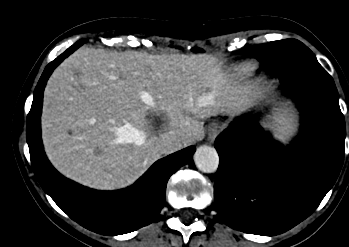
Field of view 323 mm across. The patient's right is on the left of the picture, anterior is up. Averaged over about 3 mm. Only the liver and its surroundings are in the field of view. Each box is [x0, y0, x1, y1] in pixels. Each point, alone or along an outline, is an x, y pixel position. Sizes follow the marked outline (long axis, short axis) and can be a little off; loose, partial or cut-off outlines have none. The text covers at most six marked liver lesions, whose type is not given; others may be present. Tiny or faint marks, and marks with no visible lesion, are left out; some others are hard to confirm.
CT of the upper abdomen, portal venous phase, transverse slice, narrow liver window (level 100, width 200 HU).
{"findings": "Four focal liver lesions are marked on this slice. (1) Hypoattenuating focal lesion, 2.7 x 2.5 cm, in the liver, outline 148,110 160,110 167,114 169,118 169,128 167,131 159,136 152,136 147,132 145,128 145,115. (2) Hypoattenuating lesion, 0.8 cm, in the right lobe, outline 96,148 99,148 101,150 101,152 99,154 95,154 94,150. (3) 0.7 cm hypoattenuating lesion in the right hepatic lobe, anteriorly, outline 75,70 80,71 80,74 78,76 76,76 74,74. (4) Hypoattenuating focal lesion, 0.5 cm, in the right liver lobe, within [68, 130, 72, 134]. At this size, lesions 3 and 4 are too small to characterize.", "appearance": "Lesion 1 is hypoattenuating to the liver parenchyma by about 40 HU (75 versus 115 HU).", "impression": "Multiple liver lesions, up to 2.7 cm here. All are hypoattenuating to the liver."}